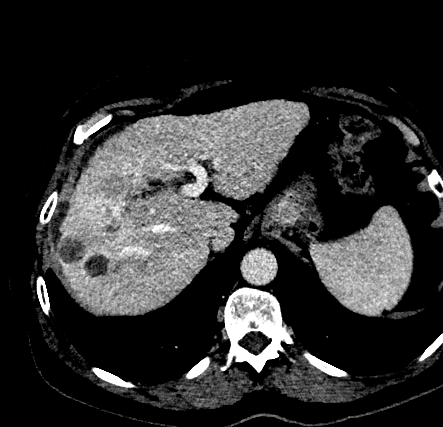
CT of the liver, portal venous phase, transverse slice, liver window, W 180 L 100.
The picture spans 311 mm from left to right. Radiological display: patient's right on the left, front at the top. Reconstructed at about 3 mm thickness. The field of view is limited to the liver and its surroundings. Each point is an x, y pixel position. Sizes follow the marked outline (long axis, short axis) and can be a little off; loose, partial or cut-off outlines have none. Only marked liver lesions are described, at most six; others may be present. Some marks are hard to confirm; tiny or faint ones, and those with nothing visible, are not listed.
FINDINGS: This slice shows at least four marked areas, which belong to at least three liver lesions. (1a) Round hypoattenuating part, 2.0 x 1.9 cm, in the right hepatic lobe, at (72, 249). (2) Hypoattenuating focal lesion, 2.2 x 1.7 cm, in the right liver lobe, at (113, 185). (1b) Hypoattenuating, poorly enhancing part, 1.9 x 1.6 cm, in the right hepatic lobe, at (98, 265). (3) Hypoattenuating lesion in the right hepatic lobe, at (110, 229). It is larger on the slices below. Part 1a measures about 60 HU against about 120 HU in the liver around it.
IMPRESSION: Multiple liver lesions in the right lobe, up to 2.2 cm here. All are hypoattenuating to the liver.